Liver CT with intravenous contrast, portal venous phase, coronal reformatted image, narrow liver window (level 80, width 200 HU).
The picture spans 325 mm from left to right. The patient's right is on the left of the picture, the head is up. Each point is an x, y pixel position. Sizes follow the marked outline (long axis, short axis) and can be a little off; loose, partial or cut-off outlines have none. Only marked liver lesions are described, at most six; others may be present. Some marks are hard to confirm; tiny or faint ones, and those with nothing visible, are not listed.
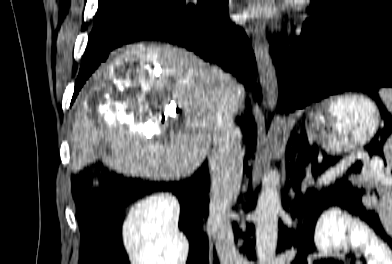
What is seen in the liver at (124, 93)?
Large lobulated heterogeneous mass in the right liver lobe. It may consist of adjoining lesions. A markedly hyperattenuating focus of over 1000 HU lies within it.
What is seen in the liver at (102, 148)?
Hypoattenuating focal lesion in the right liver lobe, about 16 x 16 mm. It is hypoattenuating to the liver parenchyma by about 35 HU (70 versus 105 HU).